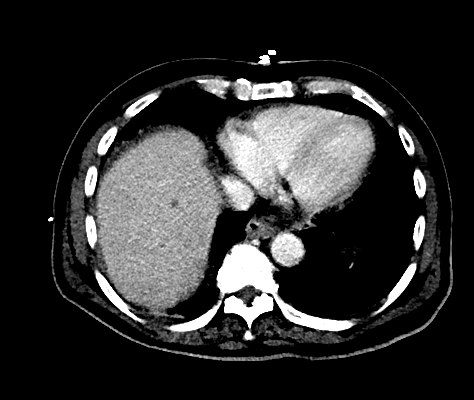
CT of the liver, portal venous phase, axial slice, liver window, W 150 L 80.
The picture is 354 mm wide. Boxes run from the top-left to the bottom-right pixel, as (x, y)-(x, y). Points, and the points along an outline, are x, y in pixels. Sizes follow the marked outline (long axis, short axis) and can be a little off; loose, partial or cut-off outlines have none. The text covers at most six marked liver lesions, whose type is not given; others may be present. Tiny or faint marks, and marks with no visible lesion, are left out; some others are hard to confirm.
- Findings: This slice shows a hypoattenuating lesion in the right hepatic lobe, about 6 mm. At this size it is too small to characterize.
- Position: (171, 200)-(177, 207).
- Impression: Hypoattenuating lesion in the right hepatic lobe, 6 mm on this slice.